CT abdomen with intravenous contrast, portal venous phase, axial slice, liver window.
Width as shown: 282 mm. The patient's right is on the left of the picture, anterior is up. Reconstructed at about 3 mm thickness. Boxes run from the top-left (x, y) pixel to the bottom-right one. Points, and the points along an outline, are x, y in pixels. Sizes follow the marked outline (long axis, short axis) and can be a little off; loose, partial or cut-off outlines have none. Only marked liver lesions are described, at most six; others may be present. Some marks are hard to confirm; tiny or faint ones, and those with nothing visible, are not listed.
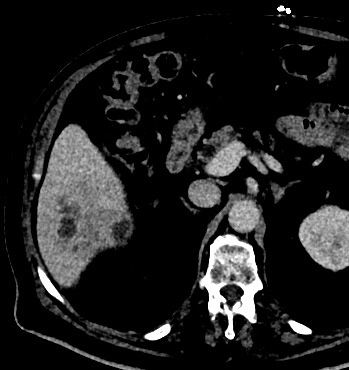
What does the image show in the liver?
This slice shows a large hypoattenuating mass in the right lobe.
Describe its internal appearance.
It measures about 70 HU against about 95 HU in the liver around it. It enhances only in part, measuring from about 25 to 90 HU. It may consist of adjoining lesions.
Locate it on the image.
Position: (81, 228).